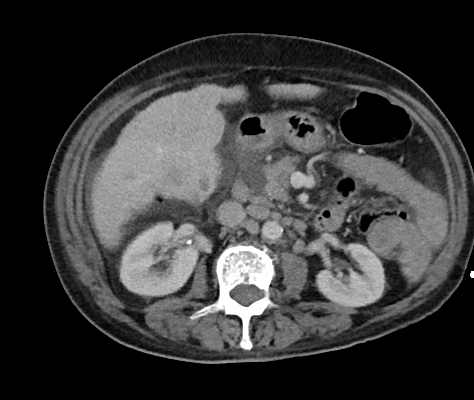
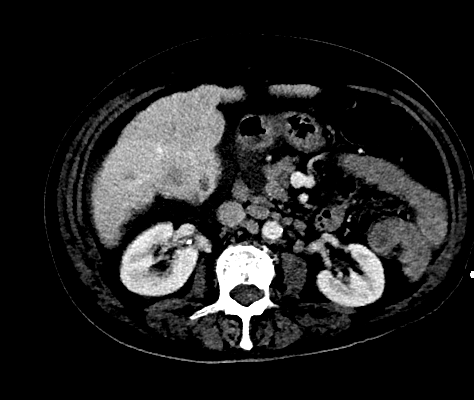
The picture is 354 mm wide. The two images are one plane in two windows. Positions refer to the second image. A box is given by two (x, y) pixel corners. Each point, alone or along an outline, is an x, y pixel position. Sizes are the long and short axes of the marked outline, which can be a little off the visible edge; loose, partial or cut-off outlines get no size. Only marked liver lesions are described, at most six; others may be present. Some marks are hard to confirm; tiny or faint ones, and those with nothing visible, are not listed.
CT of the liver with intravenous contrast, portal venous phase, axial slice, shown in an abdominal window and a narrow liver window.
This slice shows three marked liver lesions. (1) Rounded hypoattenuating lesion in the liver, at (175, 175). This slice passes near its lower end. (2) 1.0 x 0.8 cm round poorly enhancing, hypoattenuating lesion in the liver, within (199, 178)-(209, 190). (3) Hypoattenuating lesion, 0.7 cm, in the right lobe, within (125, 173)-(134, 179). Lesion 1 measures about 80 HU against about 100 HU in the liver around it.